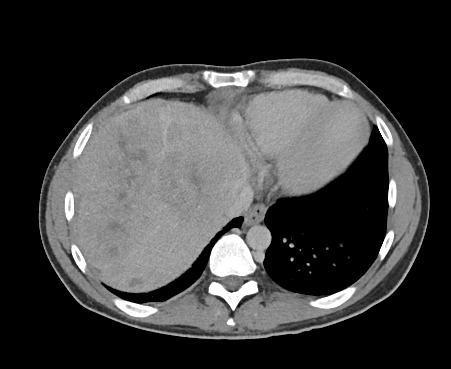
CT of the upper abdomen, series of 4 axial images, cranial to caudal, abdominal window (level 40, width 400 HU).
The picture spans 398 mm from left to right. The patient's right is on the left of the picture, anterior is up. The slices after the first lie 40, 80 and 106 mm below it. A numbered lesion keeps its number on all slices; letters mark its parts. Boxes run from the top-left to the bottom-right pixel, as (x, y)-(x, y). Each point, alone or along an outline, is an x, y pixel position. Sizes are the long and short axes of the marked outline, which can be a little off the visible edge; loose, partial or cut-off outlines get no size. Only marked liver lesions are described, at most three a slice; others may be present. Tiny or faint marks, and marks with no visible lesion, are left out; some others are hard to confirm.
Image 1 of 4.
Two marked liver lesions are seen on this slice. (1) Large heterogeneous mass lesion in the liver, at (121, 172). (2) 1.2 x 1.0 cm rounded hypoattenuating lesion in the right hepatic lobe, posteriorly, within (130, 278)-(142, 288). Lesion 1 may consist of adjoining lesions.
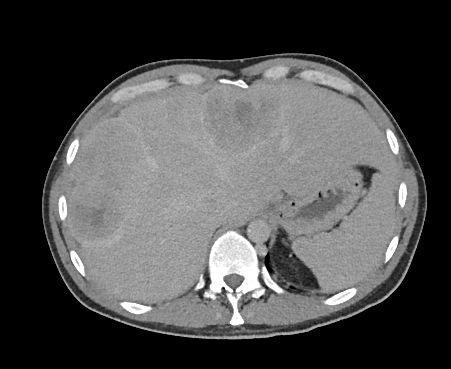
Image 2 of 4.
At least two marked liver lesions are seen on this slice. (1) Large heterogeneous lesion in the right hepatic lobe, at (116, 178). (3) Round hypoattenuating lesion, 6.6 x 5.7 cm, in the left lobe, within (204, 89)-(276, 151).
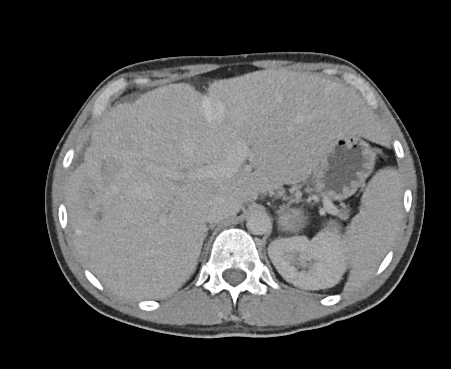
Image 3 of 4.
At least two marked liver lesions are seen on this slice. (1) Large almost isoattenuating lesion, in the right liver lobe, at (101, 178). This slice passes near its lower end. (4) Hyperattenuating focal lesion in the left liver lobe, at (212, 111). Lesion 1 measures about 75 HU against about 80 HU in the liver around it.
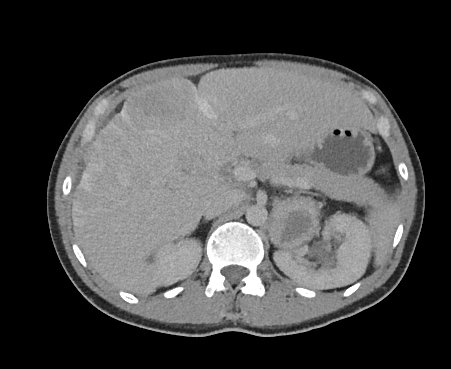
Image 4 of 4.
(5) There is a large mildly hypoattenuating mass in the liver. Its attenuation is about 70 HU; the adjacent liver is about 85 HU. Location on the image: (147, 110).
Conclusion: Five marked liver lesions are seen on these slices in both lobes.